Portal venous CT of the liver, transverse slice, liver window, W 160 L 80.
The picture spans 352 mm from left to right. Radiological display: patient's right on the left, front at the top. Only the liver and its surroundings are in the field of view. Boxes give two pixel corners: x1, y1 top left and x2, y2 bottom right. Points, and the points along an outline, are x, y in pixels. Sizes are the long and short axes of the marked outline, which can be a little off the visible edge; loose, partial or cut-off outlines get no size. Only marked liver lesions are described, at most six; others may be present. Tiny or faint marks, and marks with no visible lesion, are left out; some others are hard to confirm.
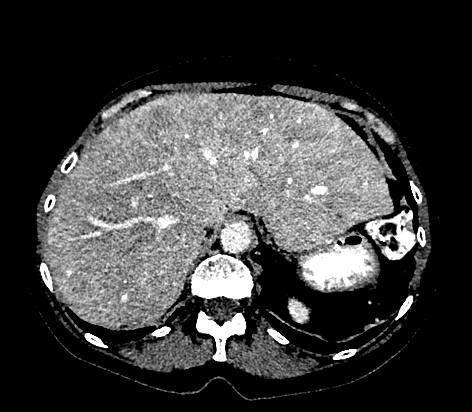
- Findings: This slice shows at least four marked liver lesions. (1) 28 x 22 mm faintly hypoattenuating lesion in the liver, outline 156,106 164,106 168,108 173,116 175,123 171,129 158,135 151,135 146,130 139,127 138,124 146,116 149,110. (2) 19 x 17 mm mildly hypoattenuating focal lesion in the right liver lobe, outline 141,221 149,223 151,225 154,235 150,241 138,243 131,236 130,230 135,223. (3) Slightly hypoattenuating lesion in the right lobe, posteriorly, at (81, 287). (4) 4 mm hypoattenuating lesion in the left hepatic lobe, outline 338,214 341,214 341,217 338,217. At this size, lesion 4 is too small to characterize.
- Appearance: Lesion 1 is hypoattenuating to the liver parenchyma by about 15 HU (90 versus 105 HU).
- Impression: Multiple liver lesions in both lobes, up to 2.8 cm here. All are hypoattenuating to the liver.